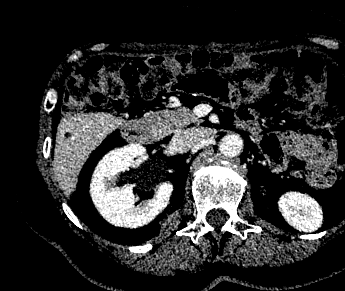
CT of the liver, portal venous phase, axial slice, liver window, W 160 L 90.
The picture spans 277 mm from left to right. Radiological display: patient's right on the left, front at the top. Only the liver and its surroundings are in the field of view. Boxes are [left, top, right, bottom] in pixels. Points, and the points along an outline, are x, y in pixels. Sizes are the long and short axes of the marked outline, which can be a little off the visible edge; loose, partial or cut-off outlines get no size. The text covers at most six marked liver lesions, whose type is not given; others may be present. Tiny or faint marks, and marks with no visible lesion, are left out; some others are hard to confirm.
Description: A hypoattenuating lesion is seen in the right liver lobe; it measures about 0.6 cm on this slice. It is too small to characterize. Position: [64, 132, 70, 138].
Conclusion: Hypoattenuating lesion in the right liver lobe, up to 6 mm here.